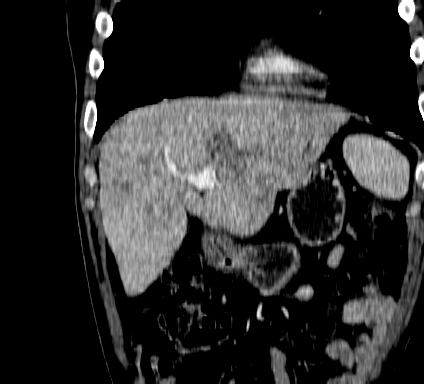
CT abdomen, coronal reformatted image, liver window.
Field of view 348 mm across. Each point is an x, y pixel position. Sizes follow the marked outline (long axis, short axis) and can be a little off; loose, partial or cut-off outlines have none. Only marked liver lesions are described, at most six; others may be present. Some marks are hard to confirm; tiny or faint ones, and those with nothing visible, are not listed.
Findings: There are three marked areas on this plane; they are parts of two liver lesions. (1a) Hypoattenuating part, in the left hepatic lobe, at (224, 153). Only its margin lies in this plane. (2) 12 x 10 mm round hypoattenuating lesion in the right liver lobe, at (126, 188). (1b) Hypoattenuating part in the left hepatic lobe, at (260, 179). Only its margin lies in this plane. Part 1a's attenuation is about 75 HU; the adjacent liver is about 100 HU. It may consist of adjoining lesions.
Summary: Multiple liver lesions in both lobes. All are hypoattenuating to the liver.